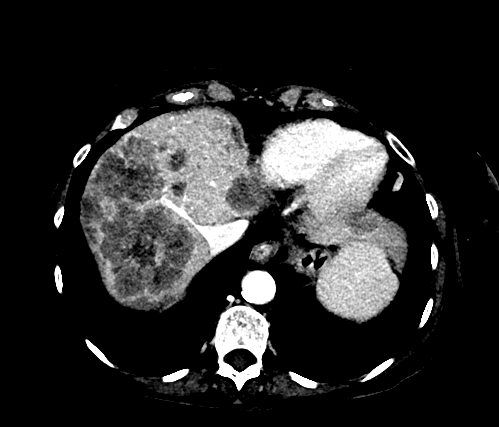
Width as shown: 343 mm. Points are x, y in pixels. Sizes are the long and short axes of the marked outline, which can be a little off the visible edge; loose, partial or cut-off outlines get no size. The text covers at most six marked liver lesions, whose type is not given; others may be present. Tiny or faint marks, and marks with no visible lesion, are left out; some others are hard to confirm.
CT of the upper abdomen, transverse slice, narrow liver window (level 110, width 150 HU).
Findings: This slice shows six marked areas that join into one lesion outside it. (1a) Lobulated hypoattenuating part, 113 by 66 mm overall, mainly in the right lobe, abutting the liver capsule, at (147, 248). (1b) Round hypoattenuating part, 31 by 27 mm, in the left lobe, at (247, 191). (1c) Hypoattenuating part in the left hepatic lobe, at (352, 222). (1d) Hypoattenuating part, 17 by 13 mm, in the liver, at (176, 161). (1e) Hypoattenuating part, 15 by 8 mm, in the left hepatic lobe, at (235, 133). (1f) Round hypoattenuating part, 11 by 10 mm, in the liver, at (178, 188). Part 1a's attenuation is about 85 HU; the adjacent liver is about 130 HU. It is heterogeneous, ranging from about 60 to 120 HU. Its outline is notched, as when neighboring lesions touch.